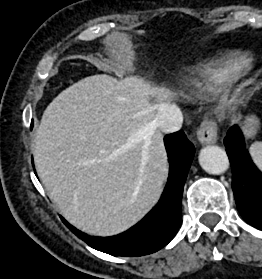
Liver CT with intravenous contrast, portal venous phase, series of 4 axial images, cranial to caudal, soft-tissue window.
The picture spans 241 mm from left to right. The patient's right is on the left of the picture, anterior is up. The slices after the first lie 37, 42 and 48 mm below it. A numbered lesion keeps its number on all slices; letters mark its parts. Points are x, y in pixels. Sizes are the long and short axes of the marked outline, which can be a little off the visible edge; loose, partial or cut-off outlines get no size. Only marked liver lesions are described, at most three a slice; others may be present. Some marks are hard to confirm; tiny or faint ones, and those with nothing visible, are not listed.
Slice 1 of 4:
(1) Hypoattenuating lesion in the liver, about 9 mm. It is too small to characterize. It lies at (152, 100).
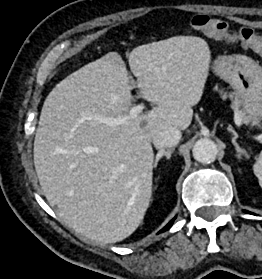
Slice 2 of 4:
This slice shows two marked liver lesions. (2) Hypoattenuating lesion in the right hepatic lobe, at (143, 123). It is larger on the slices below. (3) 5 mm hypoattenuating lesion in the right lobe, posteriorly, at (56, 208). Lesion 3 is too small to characterize.
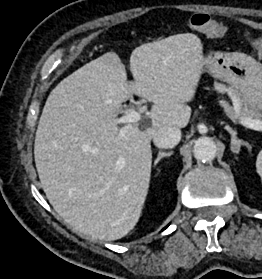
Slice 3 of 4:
(2) There is a hypoattenuating lesion in the right liver lobe, measuring about 15 by 11 mm. It measures about 5 HU against about 110 HU in the liver around it. It is well defined.
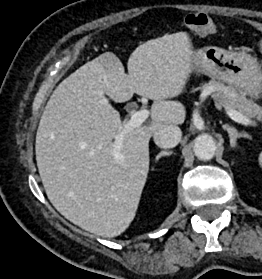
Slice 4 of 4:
(4) Hypoattenuating lesion in the right hepatic lobe, anteriorly, subcapsular, about 15 by 15 mm. It measures about 80 HU against about 110 HU in the liver around it.
Conclusion: These slices show four marked liver lesions. The largest spans 16 mm transverse, 15 mm anteroposterior and 16 mm craniocaudal, volume about 1.6 mL.